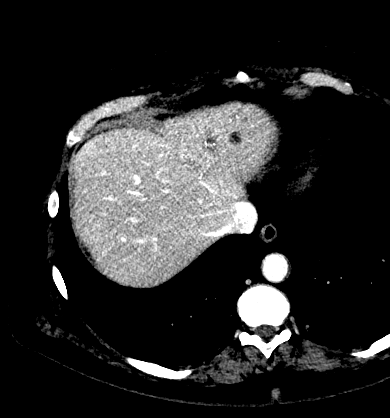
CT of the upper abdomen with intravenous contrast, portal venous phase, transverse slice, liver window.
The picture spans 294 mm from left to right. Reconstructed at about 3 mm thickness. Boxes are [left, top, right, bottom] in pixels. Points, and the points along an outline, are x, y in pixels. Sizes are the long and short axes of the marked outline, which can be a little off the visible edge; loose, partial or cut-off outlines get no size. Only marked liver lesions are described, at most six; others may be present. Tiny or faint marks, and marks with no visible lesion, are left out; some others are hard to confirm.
On this image: This slice shows two marked liver lesions. (1) 10 by 7 mm oval hypoattenuating lesion in the liver, within [206, 137, 214, 149]. (2) Hypoattenuating lesion, 8 mm, in the left liver lobe, within [231, 132, 240, 142]. Lesion 1 is hypoattenuating to the liver parenchyma by about 20 HU (90 versus 110 HU).
Conclusion: Multiple liver lesions, up to 1.0 cm here.